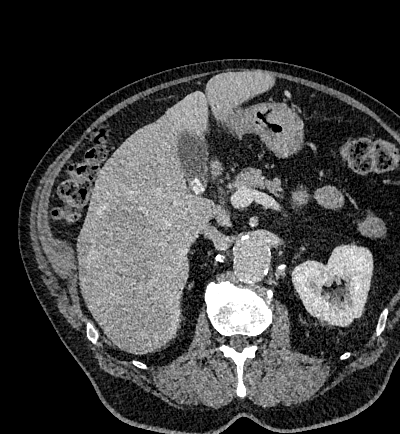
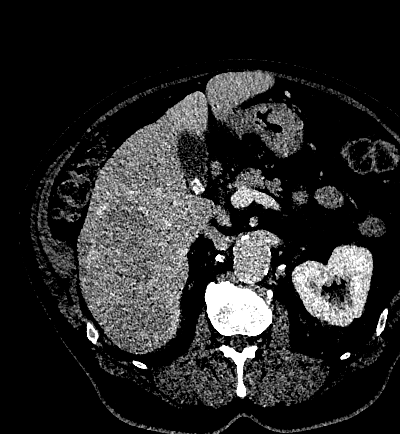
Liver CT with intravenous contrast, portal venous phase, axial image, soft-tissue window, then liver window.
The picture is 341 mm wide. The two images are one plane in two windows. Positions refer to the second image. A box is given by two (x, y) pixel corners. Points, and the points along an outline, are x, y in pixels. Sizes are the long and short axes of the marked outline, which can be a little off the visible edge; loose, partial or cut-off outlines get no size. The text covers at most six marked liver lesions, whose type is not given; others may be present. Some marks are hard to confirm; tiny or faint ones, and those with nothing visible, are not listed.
Findings: There is a heterogeneously enhancing mass in the right hepatic lobe, measuring about 128 x 72 mm. Its outline runs through (119, 198) (134, 204) (146, 218) (148, 228) (144, 247) (160, 278) (169, 287) (175, 305) (173, 320) (168, 330) (154, 342) (141, 346) (125, 344) (107, 330) (88, 303) (81, 277) (84, 255) (80, 251) (80, 241) (92, 235) (103, 211).
IMPRESSION: Heterogeneously enhancing mass, 12.8 cm, in the right hepatic lobe.